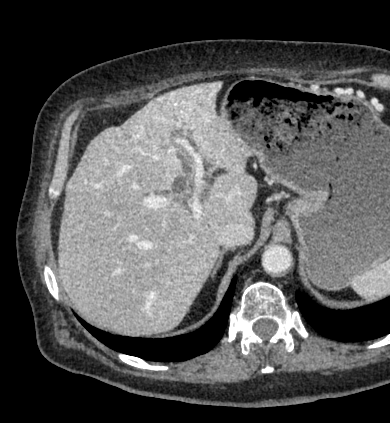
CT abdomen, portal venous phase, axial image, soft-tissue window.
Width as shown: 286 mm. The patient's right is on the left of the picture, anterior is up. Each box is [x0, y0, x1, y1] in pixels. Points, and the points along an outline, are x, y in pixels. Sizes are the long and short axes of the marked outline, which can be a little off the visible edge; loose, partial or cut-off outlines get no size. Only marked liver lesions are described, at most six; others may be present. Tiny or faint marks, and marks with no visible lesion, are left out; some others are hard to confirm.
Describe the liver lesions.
There is a rounded hypoattenuating lesion in the liver, measuring about 1.2 x 1.0 cm.
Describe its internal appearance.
It is hypoattenuating to the liver parenchyma by about 85 HU (25 versus 110 HU).
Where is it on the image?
It lies within [173, 178, 186, 192].